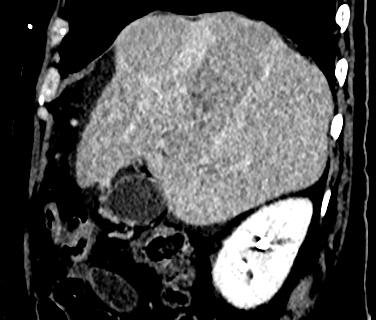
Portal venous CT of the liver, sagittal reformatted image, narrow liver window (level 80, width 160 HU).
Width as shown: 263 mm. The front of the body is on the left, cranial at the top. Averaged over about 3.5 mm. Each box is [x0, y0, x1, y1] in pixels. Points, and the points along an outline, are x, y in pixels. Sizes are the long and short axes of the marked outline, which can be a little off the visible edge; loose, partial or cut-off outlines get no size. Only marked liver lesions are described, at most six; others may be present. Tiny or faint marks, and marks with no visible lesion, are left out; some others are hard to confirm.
{"findings": "One marked liver lesion appears as two separate parts on this plane. (1a) Large lobulated hypoattenuating part in the right hepatic lobe, subcapsular, at (215, 87). (1b) Mildly hypoattenuating part, in the right lobe, abutting the liver capsule, at (153, 42).", "appearance": "Part 1a is hypoattenuating to the liver parenchyma by about 20 HU (90 versus 110 HU). Its outline is notched, as when neighboring lesions touch."}